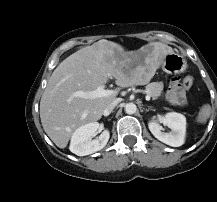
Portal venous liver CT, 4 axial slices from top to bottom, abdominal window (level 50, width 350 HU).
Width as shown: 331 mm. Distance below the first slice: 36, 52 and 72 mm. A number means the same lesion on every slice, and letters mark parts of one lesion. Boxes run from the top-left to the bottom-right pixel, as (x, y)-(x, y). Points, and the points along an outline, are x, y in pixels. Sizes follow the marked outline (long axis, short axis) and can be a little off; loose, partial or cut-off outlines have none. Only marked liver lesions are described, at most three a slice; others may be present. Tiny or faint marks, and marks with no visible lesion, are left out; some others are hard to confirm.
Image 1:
(1) This slice shows a large hypoattenuating, poorly enhancing mass mostly in the left hepatic lobe. It is hypoattenuating to the liver parenchyma by about 30 HU (60 versus 90 HU). It may consist of adjoining lesions. It lies at (126, 63).
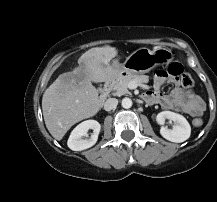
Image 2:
One marked liver lesion appears as two separate parts on this slice. (1a) Large lobulated hypoattenuating part mostly in the right hepatic lobe, abutting the liver capsule, at (78, 78). (1b) Lobulated hypoattenuating part, mainly in the left lobe, at (114, 64). Part 1a is hypoattenuating to the liver parenchyma by about 25 HU (65 versus 90 HU). It may consist of adjoining lesions.
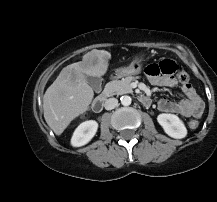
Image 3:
(1) A hypoattenuating mass lesion is seen mainly in the right lobe; it measures about 84 x 31 mm overall on this slice. It measures about 70 HU against about 90 HU in the liver around it. It may consist of adjoining lesions. Its edge follows (91, 53) (94, 53) (99, 57) (102, 55) (108, 55) (108, 59) (102, 65) (101, 68) (99, 66) (95, 66) (90, 69) (83, 70) (82, 71) (83, 79) (75, 86) (66, 85) (59, 80) (60, 76) (65, 69) (74, 68) (78, 70) (79, 63) (82, 62) (86, 56).
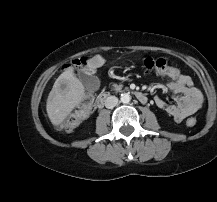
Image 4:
(1) This slice shows a round hypoattenuating lesion in the right lobe. This slice passes near its lower end. Its attenuation is about 65 HU; the adjacent liver is about 90 HU. It lies at (63, 87).
IMPRESSION: Marked liver lesions in both lobes; areas that are separate on one slice join above or below it.